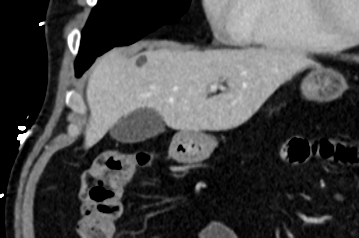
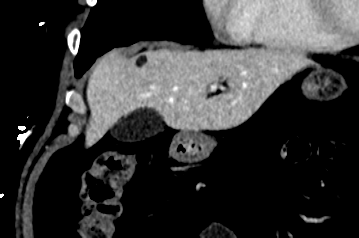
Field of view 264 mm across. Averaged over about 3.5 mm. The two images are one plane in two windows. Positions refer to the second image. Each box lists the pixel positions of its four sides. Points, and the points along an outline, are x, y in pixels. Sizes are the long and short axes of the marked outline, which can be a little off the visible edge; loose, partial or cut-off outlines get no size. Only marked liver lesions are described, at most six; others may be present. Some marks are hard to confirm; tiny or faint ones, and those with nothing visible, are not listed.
Liver CT, portal venous phase, coronal reformatted image, shown in an abdominal window and a narrow liver window.
On this image: There is a hypoattenuating lesion in the liver, measuring about 11 x 8 mm. It is hypoattenuating to the liver parenchyma by about 95 HU (15 versus 110 HU). It is well circumscribed. Its bounding box is left=135, top=54, right=146, bottom=67.
IMPRESSION: Hypoattenuating lesion in the liver, up to 1.1 cm here.